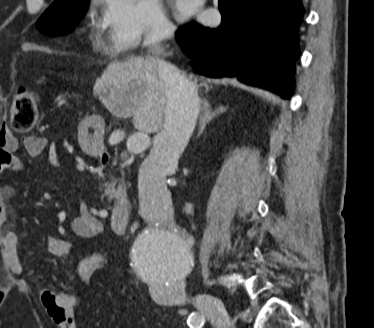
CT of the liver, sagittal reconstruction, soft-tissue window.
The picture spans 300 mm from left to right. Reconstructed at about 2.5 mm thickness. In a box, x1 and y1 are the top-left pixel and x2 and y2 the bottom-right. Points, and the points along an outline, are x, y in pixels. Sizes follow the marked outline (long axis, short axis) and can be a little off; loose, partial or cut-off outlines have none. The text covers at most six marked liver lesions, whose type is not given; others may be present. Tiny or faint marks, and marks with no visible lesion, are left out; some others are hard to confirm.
On this image: This plane shows a hypoattenuating lesion in the liver, subcapsular. It measures about 50 HU against about 75 HU in the liver around it. Location on the image: (126, 95).
Conclusion: Hypoattenuating lesion in the liver on this plane.